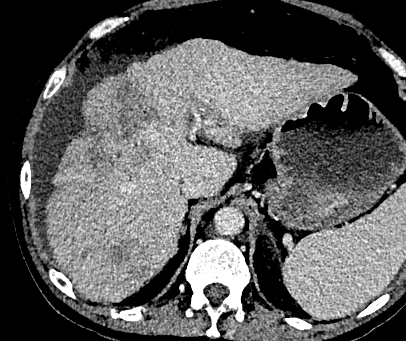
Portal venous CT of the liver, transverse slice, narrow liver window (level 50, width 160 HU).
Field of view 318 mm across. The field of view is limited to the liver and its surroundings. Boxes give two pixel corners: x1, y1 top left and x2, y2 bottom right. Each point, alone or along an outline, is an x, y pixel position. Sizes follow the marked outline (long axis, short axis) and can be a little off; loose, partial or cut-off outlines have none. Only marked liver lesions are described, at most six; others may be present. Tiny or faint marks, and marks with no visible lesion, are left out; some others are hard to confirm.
{"findings": "Three marked liver lesions are seen on this slice. (1) Large mildly hypoattenuating lesion in the liver, at (120, 110). (2) Faintly hypoattenuating lesion, 21 x 17 mm, in the right liver lobe, toward the back, within x1=108 y1=241 x2=132 y2=263. (3) Slightly hypoattenuating focal lesion in the left liver lobe, at (214, 116).", "appearance": "Lesion 1 measures about 55 HU against about 70 HU in the liver around it.", "impression": "Three liver lesions in both lobes on this slice. All are hypoattenuating to the liver."}